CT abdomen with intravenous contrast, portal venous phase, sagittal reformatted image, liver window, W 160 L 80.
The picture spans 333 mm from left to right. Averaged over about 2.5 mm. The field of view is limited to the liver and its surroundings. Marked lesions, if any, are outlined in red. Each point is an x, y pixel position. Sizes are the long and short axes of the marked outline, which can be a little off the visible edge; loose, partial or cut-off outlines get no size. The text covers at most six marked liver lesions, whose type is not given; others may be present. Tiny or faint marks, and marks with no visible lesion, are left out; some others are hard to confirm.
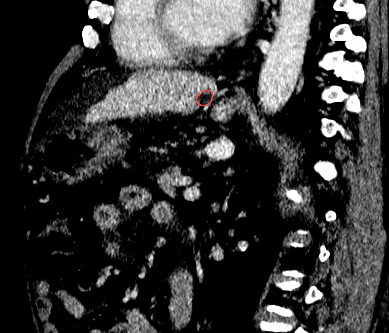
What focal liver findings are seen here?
A hypoattenuating lesion is seen in the liver; it measures about 14 by 10 mm on this plane.
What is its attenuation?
Its attenuation is about 15 HU; the adjacent liver is about 95 HU.